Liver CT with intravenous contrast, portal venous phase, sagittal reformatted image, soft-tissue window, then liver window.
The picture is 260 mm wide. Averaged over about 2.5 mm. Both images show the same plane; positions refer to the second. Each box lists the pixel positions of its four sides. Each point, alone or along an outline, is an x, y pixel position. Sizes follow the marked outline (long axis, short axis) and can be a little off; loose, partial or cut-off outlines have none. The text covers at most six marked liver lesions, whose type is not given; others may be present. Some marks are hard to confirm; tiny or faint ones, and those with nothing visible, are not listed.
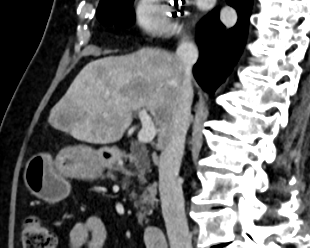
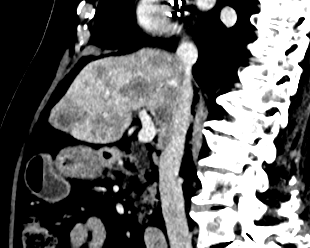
- Findings: There are at least six marked areas on this plane; they are parts of at least three liver lesions. (1a) Hypoattenuating part in the left liver lobe, at (108, 123). (1b) Hypoattenuating part in the liver, at (163, 110). (2) Round hypoattenuating lesion, 29 by 25 mm, in the left lobe, subcapsular, outline (66, 100) (72, 101) (83, 112) (85, 112) (85, 116) (71, 129) (59, 128) (52, 120) (53, 113) (57, 108) (63, 106). (1c) 31 by 21 mm hypoattenuating part mostly in the left hepatic lobe, outline (134, 77) (140, 77) (141, 79) (148, 82) (154, 88) (155, 94) (152, 99) (148, 101) (145, 100) (130, 101) (120, 93) (119, 89) (132, 80). (1d) Hypoattenuating part in the left hepatic lobe, at (100, 71). (3) Hypoattenuating lesion, in the left hepatic lobe, at (158, 61). This plane passes near its edge.
- Appearance: Part 1a measures about 80 HU against about 100 HU in the liver around it.
- Impression: Multiple liver lesions. All are hypoattenuating to the liver.